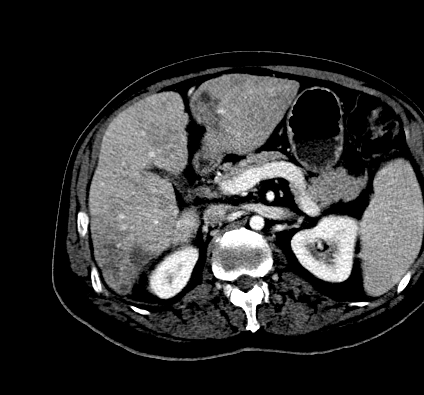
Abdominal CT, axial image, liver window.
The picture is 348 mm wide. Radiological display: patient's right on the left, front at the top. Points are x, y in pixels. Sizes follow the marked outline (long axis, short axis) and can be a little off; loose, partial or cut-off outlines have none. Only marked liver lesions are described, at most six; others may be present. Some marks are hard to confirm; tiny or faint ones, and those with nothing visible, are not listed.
Description: Two focal liver lesions are marked on this slice. (1) Lobulated hypoattenuating mass lesion in the right hepatic lobe, toward the back, at (119, 266). This slice passes near its lower end. (2) Hypoattenuating mass, 35 x 22 mm, mostly in the left hepatic lobe, at (205, 108). Lesion 1 measures about 70 HU against about 95 HU in the liver around it. It may consist of adjoining lesions.
Impression: Multiple liver lesions in both lobes.